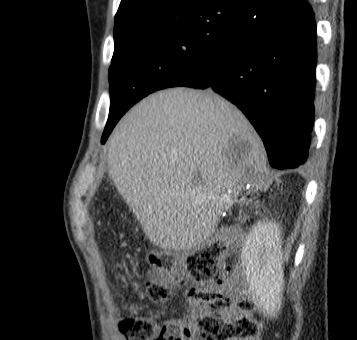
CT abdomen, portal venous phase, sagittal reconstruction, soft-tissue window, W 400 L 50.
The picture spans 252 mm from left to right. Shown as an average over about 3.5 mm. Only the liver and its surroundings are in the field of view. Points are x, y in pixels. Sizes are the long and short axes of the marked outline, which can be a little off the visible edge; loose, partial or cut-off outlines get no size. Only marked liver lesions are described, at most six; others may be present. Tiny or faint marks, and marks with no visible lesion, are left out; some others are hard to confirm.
FINDINGS: Two marked liver lesions are seen on this plane. (1) 35 x 21 mm hypoattenuating, poorly enhancing mass lesion in the liver, at (237, 153). (2) Poorly enhancing, hypoattenuating lesion, 10 x 8 mm, in the liver, at (197, 179). Lesion 1's attenuation is about 50 HU; the adjacent liver is about 80 HU.
Summary: Multiple liver lesions, up to 3.5 cm here.